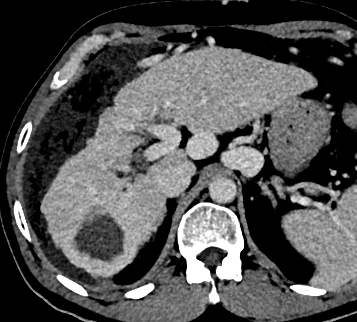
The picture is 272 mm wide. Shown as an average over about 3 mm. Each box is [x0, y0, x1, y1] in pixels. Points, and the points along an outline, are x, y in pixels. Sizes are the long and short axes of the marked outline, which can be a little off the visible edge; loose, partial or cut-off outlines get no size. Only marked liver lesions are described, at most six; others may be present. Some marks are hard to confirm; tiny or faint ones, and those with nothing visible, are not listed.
Abdominal CT with intravenous contrast, portal venous phase, axial image, liver window.
A round hypoattenuating lesion is seen in the right hepatic lobe, posteriorly; it measures about 35 x 32 mm on this slice. It is hypoattenuating to the liver parenchyma by about 75 HU (40 versus 115 HU). It is well circumscribed. Its edge follows 96,217 108,217 112,219 116,223 120,231 120,246 114,254 107,258 95,257 81,249 77,243 77,232 79,227 84,222.